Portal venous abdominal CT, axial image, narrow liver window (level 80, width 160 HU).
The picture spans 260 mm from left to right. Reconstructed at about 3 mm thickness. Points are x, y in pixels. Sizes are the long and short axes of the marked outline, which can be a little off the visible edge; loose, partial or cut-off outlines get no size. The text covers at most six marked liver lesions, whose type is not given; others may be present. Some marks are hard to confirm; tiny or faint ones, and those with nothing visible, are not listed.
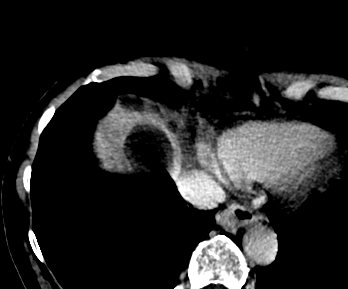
There is a hypoattenuating lesion in the liver. It measures about 0 HU against about 80 HU in the liver around it. Location on the image: (145, 141).